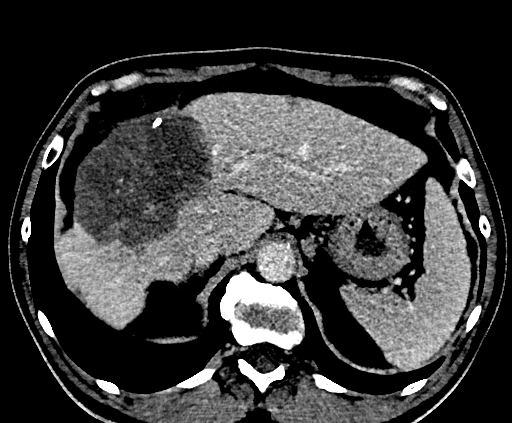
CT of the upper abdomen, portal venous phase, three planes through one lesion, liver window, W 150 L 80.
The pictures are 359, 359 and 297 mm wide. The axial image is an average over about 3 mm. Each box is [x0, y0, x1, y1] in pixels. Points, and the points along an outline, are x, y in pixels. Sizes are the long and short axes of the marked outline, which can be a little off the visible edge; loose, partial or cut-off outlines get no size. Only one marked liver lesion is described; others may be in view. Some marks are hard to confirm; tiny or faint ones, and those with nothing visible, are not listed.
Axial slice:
There is an oval hypoattenuating mass lesion mostly in the right hepatic lobe, subcapsular, measuring about 110 by 78 mm. Its attenuation is about 40 HU; the adjacent liver is about 90 HU. A markedly hyperattenuating focus of over 500 HU lies within it at (154, 124). Position: [76, 114, 210, 247].
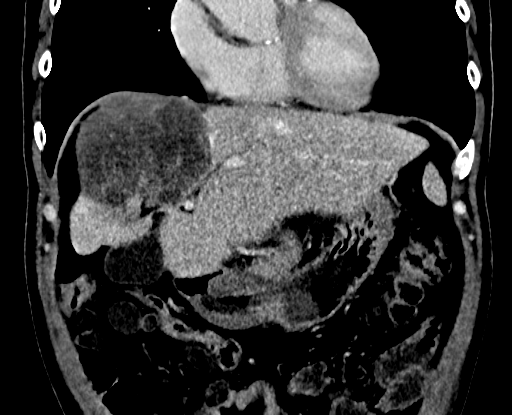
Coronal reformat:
Location on the image: (154, 147).
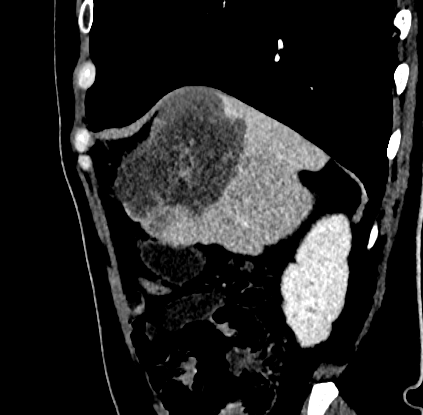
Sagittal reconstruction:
108 by 73 mm. Its bounding box is [117, 86, 245, 231].
IMPRESSION: Oval hypoattenuating mass lesion mostly in the right hepatic lobe.